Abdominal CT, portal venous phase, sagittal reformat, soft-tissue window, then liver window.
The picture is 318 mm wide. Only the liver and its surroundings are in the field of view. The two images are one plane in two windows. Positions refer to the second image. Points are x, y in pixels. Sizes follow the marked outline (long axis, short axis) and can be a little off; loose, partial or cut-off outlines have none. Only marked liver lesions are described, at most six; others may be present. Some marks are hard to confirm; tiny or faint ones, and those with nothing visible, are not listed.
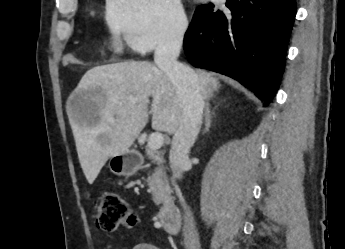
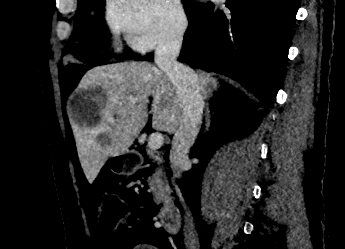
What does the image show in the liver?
At least two marked liver lesions are seen on this plane. (1) Hypoattenuating, poorly enhancing lesion, 42 x 34 mm, in the left lobe, at (86, 105). (2) 15 x 14 mm rounded hypoattenuating lesion in the left lobe, at (104, 139).
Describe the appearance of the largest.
Lesion 1 is hypoattenuating to the liver parenchyma by about 65 HU (45 versus 110 HU).